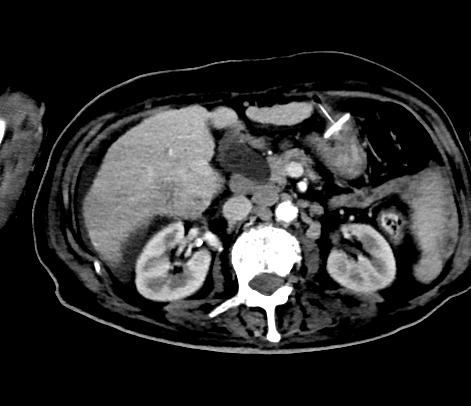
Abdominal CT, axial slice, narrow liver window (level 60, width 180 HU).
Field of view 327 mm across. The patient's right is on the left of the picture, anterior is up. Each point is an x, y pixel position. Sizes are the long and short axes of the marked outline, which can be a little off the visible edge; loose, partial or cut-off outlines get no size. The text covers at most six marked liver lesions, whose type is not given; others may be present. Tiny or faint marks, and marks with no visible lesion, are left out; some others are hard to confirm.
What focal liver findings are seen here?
A hypoattenuating lesion is seen in the right hepatic lobe.
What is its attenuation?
Its attenuation is about 60 HU; the adjacent liver is about 80 HU.
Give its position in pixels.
Location on the image: (168, 190).